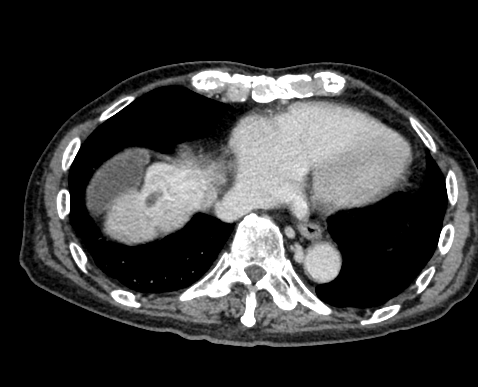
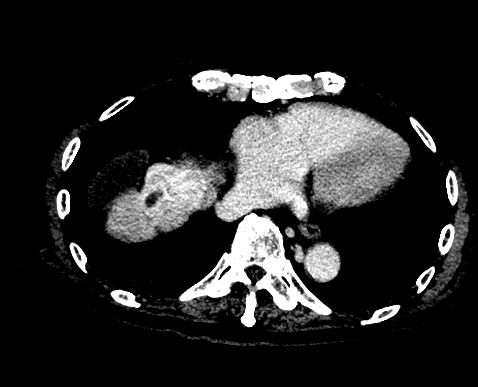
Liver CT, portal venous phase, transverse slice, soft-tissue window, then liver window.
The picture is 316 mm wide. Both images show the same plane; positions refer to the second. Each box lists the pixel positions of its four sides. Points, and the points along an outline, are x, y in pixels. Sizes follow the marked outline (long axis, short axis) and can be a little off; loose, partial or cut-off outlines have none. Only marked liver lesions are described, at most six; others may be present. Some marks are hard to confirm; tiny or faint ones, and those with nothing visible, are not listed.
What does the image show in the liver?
A heterogeneously enhancing lesion is seen mainly in the right lobe. This slice passes near its upper end.
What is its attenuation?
It ranges from about 85 to 180 HU.
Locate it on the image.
Location on the image: (164, 186).